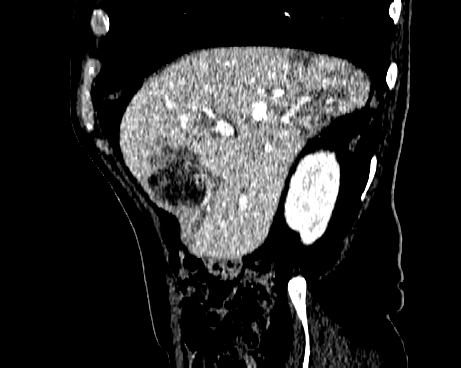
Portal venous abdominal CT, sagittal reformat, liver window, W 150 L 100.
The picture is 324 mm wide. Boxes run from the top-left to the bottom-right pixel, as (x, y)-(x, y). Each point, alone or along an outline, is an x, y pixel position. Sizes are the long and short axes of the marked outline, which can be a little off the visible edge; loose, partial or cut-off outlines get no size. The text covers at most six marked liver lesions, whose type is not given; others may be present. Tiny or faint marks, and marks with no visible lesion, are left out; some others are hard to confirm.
Findings: Two marked liver lesions are seen on this plane. (1) 52 x 43 mm hypoattenuating mass lesion in the right hepatic lobe, within (149, 143)-(218, 207). (2) Hypoattenuating focal lesion, in the right lobe, toward the back, at (323, 119). Only its margin lies in this plane. Lesion 1 is hypoattenuating to the liver parenchyma by about 60 HU (60 versus 120 HU). It enhances only in part, measuring from about 20 to 110 HU.
IMPRESSION: Two liver lesions in the right lobe, the largest 5.2 cm on this plane.